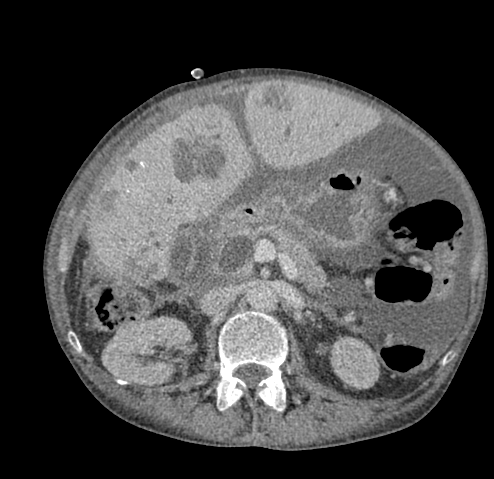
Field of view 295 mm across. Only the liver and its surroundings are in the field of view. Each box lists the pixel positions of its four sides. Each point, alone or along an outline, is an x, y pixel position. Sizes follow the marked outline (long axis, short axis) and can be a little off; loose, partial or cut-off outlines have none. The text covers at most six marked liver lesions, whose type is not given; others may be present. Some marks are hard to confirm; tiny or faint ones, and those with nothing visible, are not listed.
Portal venous CT of the liver, axial image, soft-tissue window, W 400 L 40.
Five focal liver lesions are marked on this slice. (1) Hypoattenuating lesion mostly in the left hepatic lobe, at (200, 155). (2) Hypoattenuating lesion in the right lobe, at (140, 267). (3) Hypoattenuating lesion in the left hepatic lobe, at (283, 102). (4) Hypoattenuating focal lesion, 15 by 12 mm, in the right lobe, within left=98, top=189, right=118, bottom=211. (5) Hypoattenuating lesion, 8 mm, in the liver, within left=125, top=160, right=136, bottom=170. Lesion 5 is too small to characterize. Lesion 1 measures about 45 HU against about 105 HU in the liver around it. It enhances only in part, measuring from about 20 to 90 HU. It is well defined.